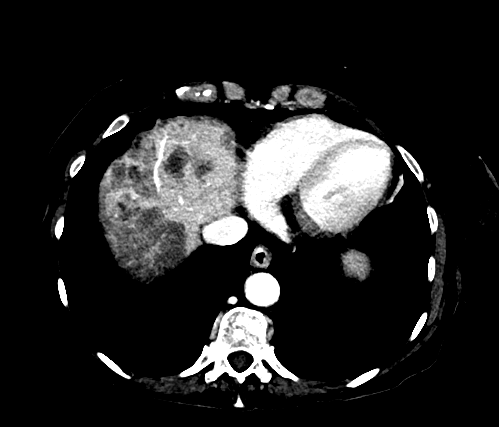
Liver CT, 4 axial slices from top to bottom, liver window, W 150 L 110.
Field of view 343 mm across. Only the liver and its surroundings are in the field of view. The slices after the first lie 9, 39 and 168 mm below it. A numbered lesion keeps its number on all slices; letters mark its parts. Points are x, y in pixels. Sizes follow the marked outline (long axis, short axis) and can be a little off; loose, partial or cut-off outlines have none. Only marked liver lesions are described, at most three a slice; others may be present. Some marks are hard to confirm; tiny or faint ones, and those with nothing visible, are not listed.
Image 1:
There are at least three marked areas on this slice; they are parts of at least two liver lesions. (1a) Large hypoattenuating part, mainly in the right lobe, at (162, 244). This slice passes near its upper end. (1b) Lobulated hypoattenuating part, in the liver, at (178, 163). It is larger on the slices below. (2) Hypoattenuating lesion in the left liver lobe, at (227, 139). Part 1a is hypoattenuating to the liver parenchyma by about 45 HU (90 versus 135 HU). It is heterogeneous, ranging from about 65 to 120 HU.
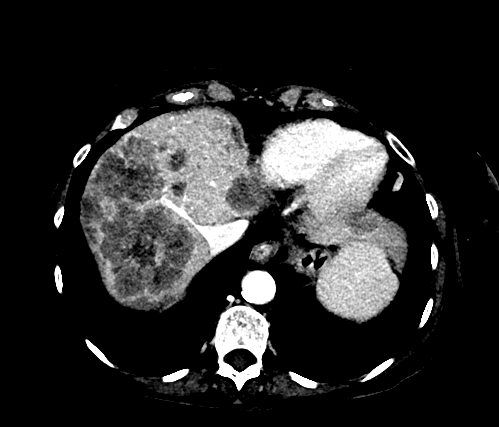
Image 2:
One marked liver lesion appears as six separate parts on this slice. (1a) Lobulated hypoattenuating part mostly in the right hepatic lobe, subcapsular, 11.3 x 6.6 cm overall, at (147, 248). (1b) Rounded hypoattenuating part, 3.1 x 2.7 cm, in the left hepatic lobe, at (247, 191). (1c) Hypoattenuating part in the left liver lobe, at (352, 222). Part 1a is hypoattenuating to the liver parenchyma by about 45 HU (85 versus 130 HU). It is heterogeneous, ranging from about 60 to 120 HU.
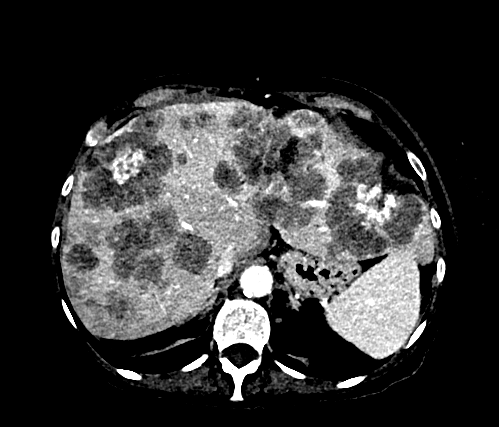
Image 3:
There are seven marked areas on this slice; they are parts of three liver lesions. (1a) Large hypoattenuating part, mainly in the left lobe, at (271, 159). (1b) Hypoattenuating part mostly in the right hepatic lobe, 11.8 x 7.3 cm overall, at (127, 171). (3) 2.3 x 1.9 cm round hypoattenuating lesion in the right liver lobe, at (80, 256). Part 1a is hypoattenuating to the liver parenchyma by about 40 HU (95 versus 135 HU). Its attenuation is heterogeneous, from about 50 to 155 HU.
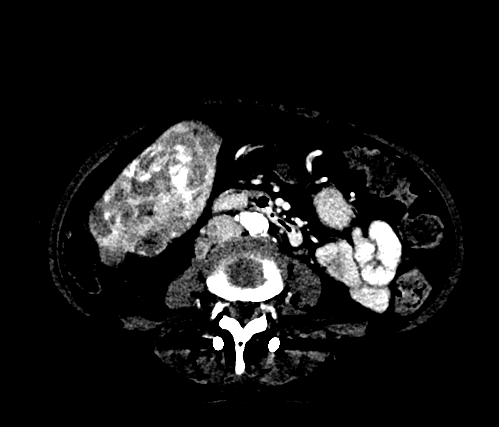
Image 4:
(1) This slice shows a large lesion mainly in the right lobe. This slice passes near its lower end. Its attenuation is heterogeneous. It lies at (158, 197).
IMPRESSION: Marked liver lesions in both lobes; areas that are separate on one slice join above or below it.